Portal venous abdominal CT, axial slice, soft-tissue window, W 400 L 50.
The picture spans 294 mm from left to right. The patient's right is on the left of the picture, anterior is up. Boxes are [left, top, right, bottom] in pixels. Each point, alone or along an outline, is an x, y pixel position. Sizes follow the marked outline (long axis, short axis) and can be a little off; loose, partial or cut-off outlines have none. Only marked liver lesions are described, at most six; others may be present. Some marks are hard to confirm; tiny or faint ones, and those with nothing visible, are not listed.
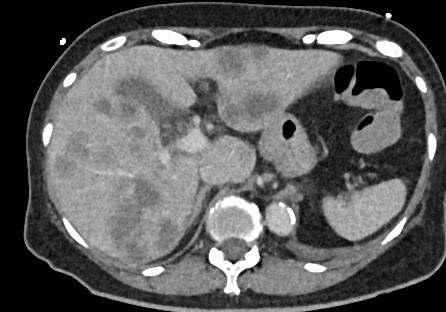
On this image: Five marked liver lesions are seen on this slice. (1) Lobulated hypoattenuating lesion in the right liver lobe, toward the back, abutting the liver capsule, at (126, 221). (2) Hypoattenuating mass, in the right hepatic lobe, at (79, 147). (3) 40 x 21 mm poorly enhancing, hypoattenuating mass lesion in the liver, within [222, 91, 280, 124]. (4) Hypoattenuating lesion, mostly in the right hepatic lobe, at (126, 110). (5) 36 x 21 mm poorly enhancing, hypoattenuating mass lesion in the left hepatic lobe, abutting the liver capsule, within [215, 47, 266, 77]. Lesion 1 is hypoattenuating to the liver parenchyma by about 45 HU (55 versus 100 HU). It enhances only in part, measuring from about 30 to 95 HU. It may consist of adjoining lesions.
Impression: Multiple liver lesions in both lobes. All are hypoattenuating to the liver.